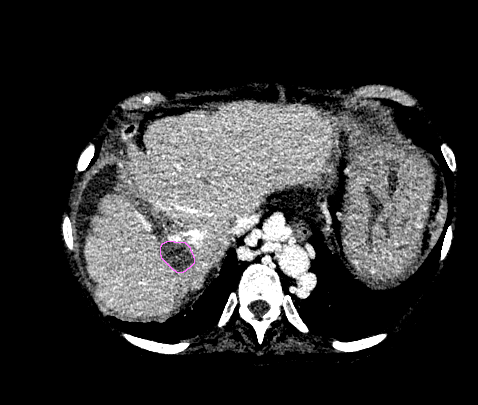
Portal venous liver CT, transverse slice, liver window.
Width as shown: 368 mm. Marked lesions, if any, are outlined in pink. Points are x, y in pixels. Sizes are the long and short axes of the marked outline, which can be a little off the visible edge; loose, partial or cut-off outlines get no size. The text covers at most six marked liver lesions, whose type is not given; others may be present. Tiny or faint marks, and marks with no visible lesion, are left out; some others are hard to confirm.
Description: There is an ovoid hypoattenuating, poorly enhancing lesion in the right liver lobe, measuring about 28 by 21 mm. It measures about 50 HU against about 100 HU in the liver around it.
IMPRESSION: Ovoid hypoattenuating, poorly enhancing lesion in the right liver lobe, up to 2.8 cm here.